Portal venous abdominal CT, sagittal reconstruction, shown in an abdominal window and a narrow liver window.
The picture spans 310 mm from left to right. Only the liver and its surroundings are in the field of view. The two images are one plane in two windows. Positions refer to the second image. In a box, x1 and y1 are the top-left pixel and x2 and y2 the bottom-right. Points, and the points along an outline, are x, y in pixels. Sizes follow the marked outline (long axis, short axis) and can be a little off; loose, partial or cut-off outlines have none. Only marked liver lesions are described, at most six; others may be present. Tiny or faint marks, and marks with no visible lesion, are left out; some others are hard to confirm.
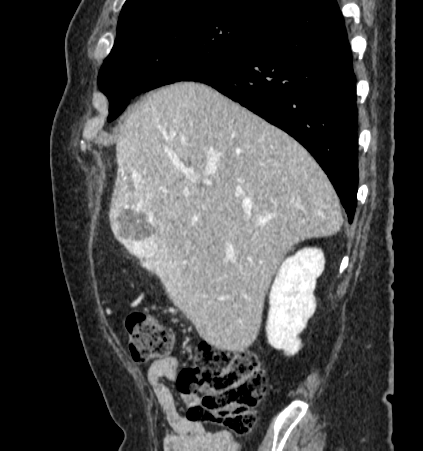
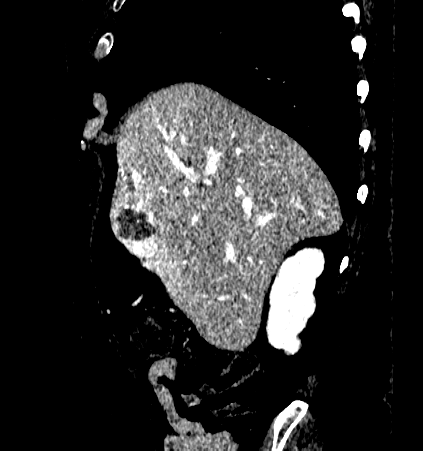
Description: A hypoattenuating, poorly enhancing focal lesion is seen in the right liver lobe, toward the front; it measures about 29 by 23 mm on this plane. It is hypoattenuating to the liver parenchyma by about 65 HU (60 versus 125 HU). It is well defined. Its bounding box is x1=117 y1=209 x2=154 y2=239.
IMPRESSION: Hypoattenuating, poorly enhancing focal lesion in the right liver lobe, up to 2.9 cm here.